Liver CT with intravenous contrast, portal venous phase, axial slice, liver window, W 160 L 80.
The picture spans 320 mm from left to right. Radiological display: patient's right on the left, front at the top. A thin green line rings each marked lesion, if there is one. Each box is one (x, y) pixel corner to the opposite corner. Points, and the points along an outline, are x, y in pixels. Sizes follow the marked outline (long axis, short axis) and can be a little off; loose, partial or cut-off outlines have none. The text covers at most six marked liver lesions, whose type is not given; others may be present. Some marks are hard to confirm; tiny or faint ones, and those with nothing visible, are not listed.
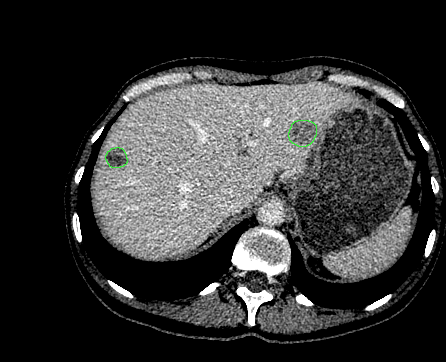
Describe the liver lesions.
Two focal liver lesions are marked on this slice. (1) Rounded hypoattenuating focal lesion, 20 x 18 mm, in the left hepatic lobe, at (302, 133). (2) 15 x 14 mm poorly enhancing, hypoattenuating lesion in the right hepatic lobe, at (116, 157).
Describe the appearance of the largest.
Lesion 1 measures about 70 HU against about 95 HU in the liver around it.